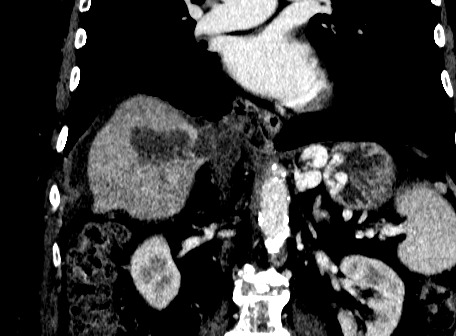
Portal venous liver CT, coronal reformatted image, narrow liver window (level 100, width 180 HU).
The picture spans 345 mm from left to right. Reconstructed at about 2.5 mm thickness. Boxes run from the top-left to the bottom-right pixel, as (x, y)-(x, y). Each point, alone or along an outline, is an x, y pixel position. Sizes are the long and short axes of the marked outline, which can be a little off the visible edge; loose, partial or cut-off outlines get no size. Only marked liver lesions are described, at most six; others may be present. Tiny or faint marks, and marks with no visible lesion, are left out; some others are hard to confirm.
FINDINGS: Large poorly enhancing, hypoattenuating mass lesion mainly in the right lobe. Its attenuation is about 45 HU; the adjacent liver is about 100 HU. It may consist of adjoining lesions. Position: (153, 147).
IMPRESSION: Large poorly enhancing, hypoattenuating mass lesion mainly in the right lobe on this plane.